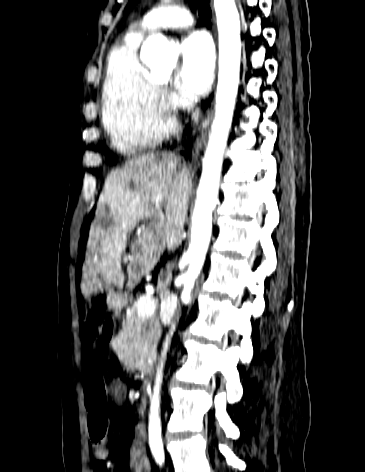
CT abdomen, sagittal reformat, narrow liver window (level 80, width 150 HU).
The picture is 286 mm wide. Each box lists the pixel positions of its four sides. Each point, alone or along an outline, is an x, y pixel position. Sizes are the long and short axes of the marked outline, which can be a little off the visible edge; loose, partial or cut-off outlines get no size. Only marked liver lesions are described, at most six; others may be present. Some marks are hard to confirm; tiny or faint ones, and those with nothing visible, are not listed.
Findings: This plane shows at least four marked areas, which belong to at least three liver lesions. (1) 2.2 x 1.6 cm oval hypoattenuating lesion in the left lobe, outline (100, 204) (109, 204) (111, 214) (114, 220) (114, 224) (110, 227) (110, 229) (98, 229) (98, 227) (95, 226) (95, 217). (2a) Lobulated mildly hypoattenuating part in the liver, at (136, 268). This plane passes near its edge. (2b) Hypoattenuating part, in the liver, at (153, 226). Only its margin lies in this plane. (3) 0.9 x 0.7 cm hypoattenuating lesion in the left hepatic lobe, outline (131, 179) (135, 181) (136, 184) (136, 188) (134, 188) (133, 191) (131, 188) (128, 188) (127, 185) (128, 181) (130, 181). Lesion 3 is too small to characterize. Lesion 1 measures about 75 HU against about 115 HU in the liver around it.
Summary: Multiple liver lesions. All are hypoattenuating to the liver.